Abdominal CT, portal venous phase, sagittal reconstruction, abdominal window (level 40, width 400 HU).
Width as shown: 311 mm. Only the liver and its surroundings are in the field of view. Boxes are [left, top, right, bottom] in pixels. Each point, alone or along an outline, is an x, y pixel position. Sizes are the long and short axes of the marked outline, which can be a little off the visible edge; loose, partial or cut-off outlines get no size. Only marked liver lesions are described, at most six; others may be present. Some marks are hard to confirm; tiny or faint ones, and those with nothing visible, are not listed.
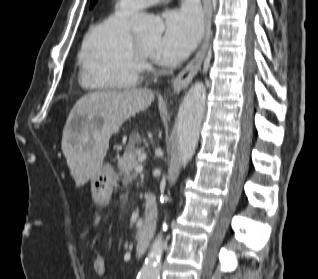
Findings: There is a hypoattenuating lesion in the left hepatic lobe, measuring about 4.2 x 3.9 cm. Its attenuation is about 50 HU; the adjacent liver is about 80 HU. It enhances only in part, measuring from about 20 to 85 HU. Its edge follows 75,113 83,113 84,115 88,115 89,117 99,115 103,119 102,128 100,130 95,130 93,133 94,146 93,151 91,151 90,153 89,151 83,151 80,146 71,146 66,140 66,127 72,115 74,115.
Impression: Hypoattenuating lesion in the left hepatic lobe, up to 4.2 cm here.